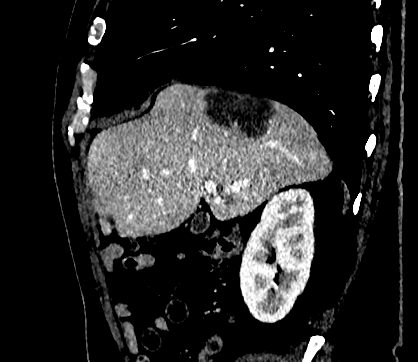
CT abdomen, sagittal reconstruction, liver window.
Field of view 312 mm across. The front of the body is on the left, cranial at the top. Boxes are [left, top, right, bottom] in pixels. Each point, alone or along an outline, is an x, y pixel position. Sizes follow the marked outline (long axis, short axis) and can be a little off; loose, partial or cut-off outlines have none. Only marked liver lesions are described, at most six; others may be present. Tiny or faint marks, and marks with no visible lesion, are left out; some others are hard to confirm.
Description: Ovoid hypoattenuating lesion in the right hepatic lobe, subcapsular, about 5.3 x 3.3 cm. It is hypoattenuating to the liver parenchyma by about 65 HU (30 versus 95 HU). Its margin is well defined. It lies within [204, 88, 273, 137].
Summary: Ovoid hypoattenuating lesion, 5.3 cm, in the right hepatic lobe.